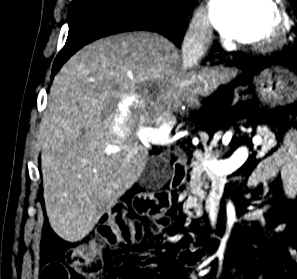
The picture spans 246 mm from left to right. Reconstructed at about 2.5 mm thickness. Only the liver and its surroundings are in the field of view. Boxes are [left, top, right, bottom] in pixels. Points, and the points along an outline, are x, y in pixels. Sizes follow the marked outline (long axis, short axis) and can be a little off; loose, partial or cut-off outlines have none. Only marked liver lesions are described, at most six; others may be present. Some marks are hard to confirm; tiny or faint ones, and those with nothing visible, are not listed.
Abdominal CT, coronal reconstruction, liver window.
On this image: Large lobulated slightly hypoattenuating mass in the liver. It measures about 60 HU against about 75 HU in the liver around it. Its attenuation is heterogeneous, from about 25 to 85 HU. It could be a cluster of lesions or two adjacent lesions that have merged. Position: (159, 96).
IMPRESSION: Large lobulated slightly hypoattenuating mass in the liver on this plane.